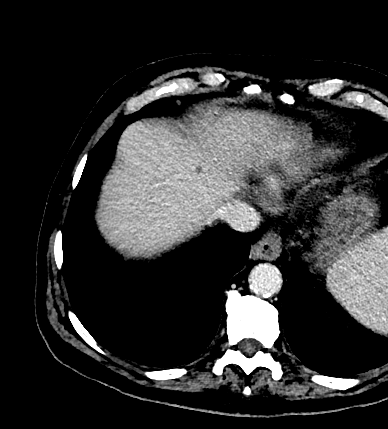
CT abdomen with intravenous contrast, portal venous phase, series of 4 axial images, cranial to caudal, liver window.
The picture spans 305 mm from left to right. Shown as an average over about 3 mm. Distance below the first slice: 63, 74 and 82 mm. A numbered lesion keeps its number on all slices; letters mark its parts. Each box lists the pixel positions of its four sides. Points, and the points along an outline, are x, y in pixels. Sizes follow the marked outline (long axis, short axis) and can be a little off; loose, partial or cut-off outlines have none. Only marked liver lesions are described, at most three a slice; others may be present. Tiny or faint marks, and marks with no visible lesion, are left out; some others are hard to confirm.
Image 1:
(1) There is a hypoattenuating focal lesion in the liver, measuring about 0.6 cm. At this size it is too small to characterize. Location on the image: left=196, top=166, right=201, bottom=172.
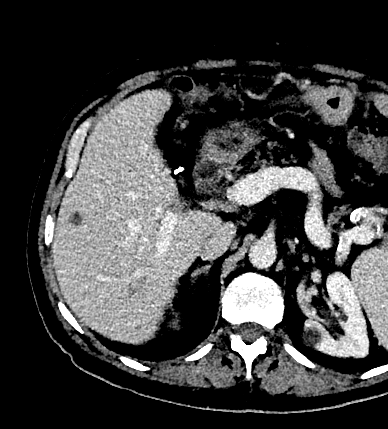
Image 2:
Two focal liver lesions are marked on this slice. (2) 1.1 x 1.0 cm rounded hypoattenuating focal lesion in the right lobe, within left=69, top=212, right=82, bottom=225. (3) Hypoattenuating lesion, in the right lobe, posteriorly, at (132, 290). This slice passes near its upper end. Lesion 2's attenuation is about 25 HU; the adjacent liver is about 75 HU.
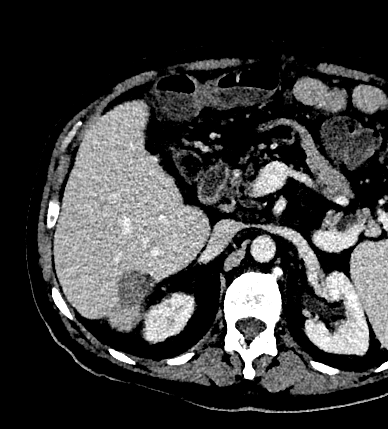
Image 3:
(3) This slice shows a poorly enhancing, hypoattenuating mass in the right lobe, posteriorly, about 3.4 x 2.6 cm. It measures about 35 HU against about 75 HU in the liver around it. Location on the image: left=117, top=270, right=153, bottom=308.
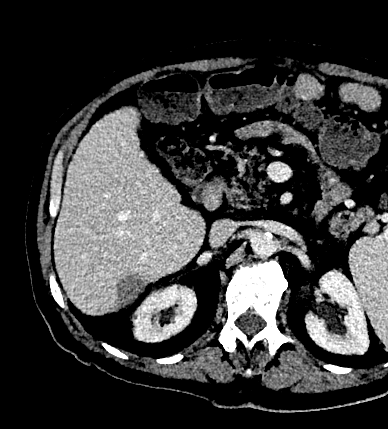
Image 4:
(3) Poorly enhancing, hypoattenuating focal lesion in the right hepatic lobe, posteriorly, subcapsular, about 2.6 x 2.1 cm. It measures about 40 HU against about 75 HU in the liver around it. Position: left=117, top=274, right=144, bottom=304.
IMPRESSION: These slices show three marked liver lesions.